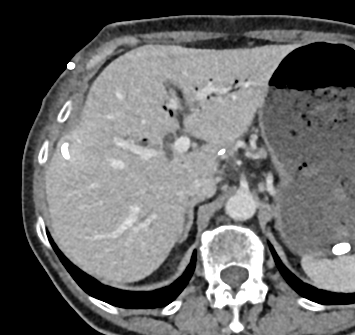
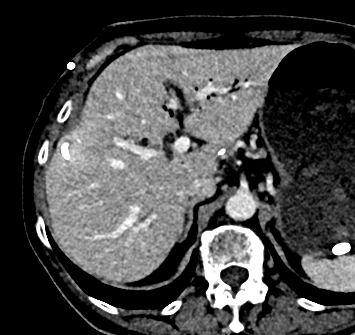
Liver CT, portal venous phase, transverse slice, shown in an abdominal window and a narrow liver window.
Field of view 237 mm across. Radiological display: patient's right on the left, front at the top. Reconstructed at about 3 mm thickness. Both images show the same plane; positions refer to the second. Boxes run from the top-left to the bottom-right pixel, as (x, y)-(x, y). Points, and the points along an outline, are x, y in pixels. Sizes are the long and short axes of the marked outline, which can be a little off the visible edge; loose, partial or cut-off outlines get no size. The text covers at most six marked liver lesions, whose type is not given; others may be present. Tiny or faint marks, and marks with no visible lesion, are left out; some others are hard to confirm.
- Findings: This slice shows an ovoid markedly hyperattenuating focal lesion in the right liver lobe. This slice passes near its lower end.
- Appearance: It contains markedly hyperattenuating material (over 1000 HU) at (64, 148).
- Position: It lies at (64, 150).
- Impression: Ovoid markedly hyperattenuating focal lesion in the right liver lobe.